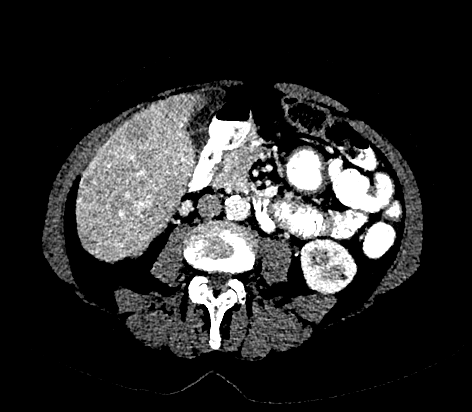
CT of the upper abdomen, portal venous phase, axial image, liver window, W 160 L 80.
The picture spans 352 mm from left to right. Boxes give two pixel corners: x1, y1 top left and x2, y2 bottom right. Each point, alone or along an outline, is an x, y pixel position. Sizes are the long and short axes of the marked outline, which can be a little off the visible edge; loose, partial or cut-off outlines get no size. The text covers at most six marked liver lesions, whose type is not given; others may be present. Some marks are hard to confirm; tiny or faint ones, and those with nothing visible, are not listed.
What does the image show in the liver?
There is a faintly hypoattenuating lesion in the liver, measuring about 2.1 x 1.6 cm.
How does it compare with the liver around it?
It is hypoattenuating to the liver parenchyma by about 15 HU (90 versus 105 HU).
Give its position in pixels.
Position: x1=126 y1=120 x2=150 y2=141.